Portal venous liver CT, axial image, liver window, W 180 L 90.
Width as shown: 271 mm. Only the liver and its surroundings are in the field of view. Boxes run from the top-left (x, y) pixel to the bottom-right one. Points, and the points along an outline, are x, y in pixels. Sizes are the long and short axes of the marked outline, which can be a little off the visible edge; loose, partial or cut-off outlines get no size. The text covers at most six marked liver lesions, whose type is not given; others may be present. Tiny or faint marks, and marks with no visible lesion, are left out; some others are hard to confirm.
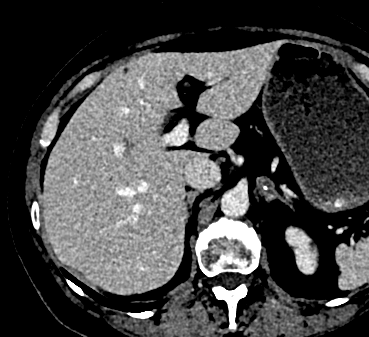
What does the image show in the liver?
This slice shows a hypoattenuating lesion in the liver, about 5 mm. It is too small to characterize.
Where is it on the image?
Its bounding box is (123, 67) to (128, 73).